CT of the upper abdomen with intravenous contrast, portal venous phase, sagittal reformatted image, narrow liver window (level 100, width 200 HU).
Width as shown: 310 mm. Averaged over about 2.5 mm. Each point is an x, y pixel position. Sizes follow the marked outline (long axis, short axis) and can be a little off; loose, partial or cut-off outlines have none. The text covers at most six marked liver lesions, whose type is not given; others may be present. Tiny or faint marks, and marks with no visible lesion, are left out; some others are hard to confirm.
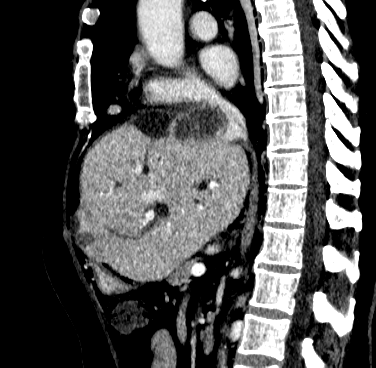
- Findings: Two focal liver lesions are marked on this plane. (1) Large hypoattenuating lesion, in the liver, at (198, 122). This plane passes near its edge. (2) 1.5 x 1.2 cm hypoattenuating focal lesion in the left lobe, at (84, 238).
- Appearance: Lesion 1's attenuation is about 55 HU; the adjacent liver is about 125 HU. It is partially enhancing, ranging from about 35 to 135 HU.
- Impression: Two liver lesions on this plane.